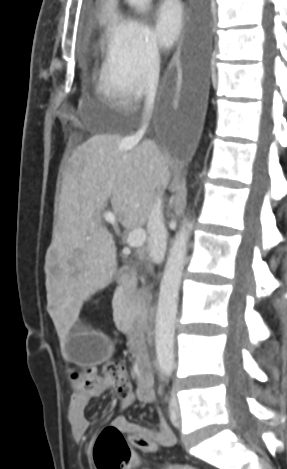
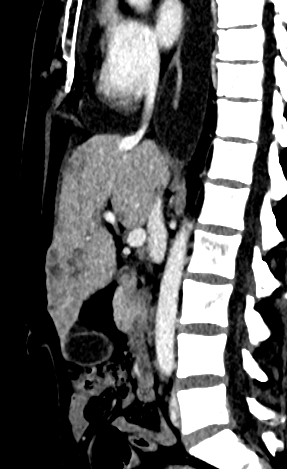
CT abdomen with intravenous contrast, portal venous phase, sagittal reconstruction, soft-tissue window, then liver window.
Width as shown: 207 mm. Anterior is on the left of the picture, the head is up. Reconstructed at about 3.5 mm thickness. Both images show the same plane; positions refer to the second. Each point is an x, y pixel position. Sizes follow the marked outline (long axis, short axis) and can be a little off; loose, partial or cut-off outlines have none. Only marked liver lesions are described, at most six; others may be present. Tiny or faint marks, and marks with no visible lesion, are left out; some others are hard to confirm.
Findings: This plane shows a lobulated hypoattenuating mass lesion in the left lobe, abutting the liver capsule. It measures about 80 HU against about 100 HU in the liver around it. It could be a cluster of lesions or two adjacent lesions that have merged. Location on the image: (63, 269).
IMPRESSION: Lobulated hypoattenuating mass lesion in the left lobe.